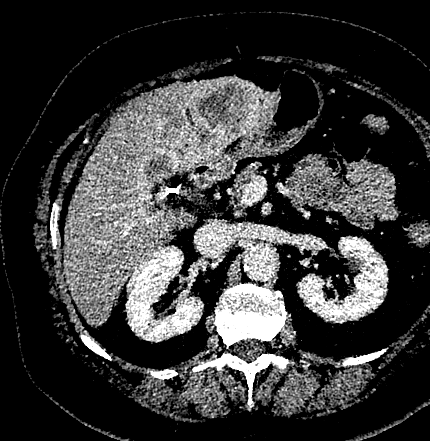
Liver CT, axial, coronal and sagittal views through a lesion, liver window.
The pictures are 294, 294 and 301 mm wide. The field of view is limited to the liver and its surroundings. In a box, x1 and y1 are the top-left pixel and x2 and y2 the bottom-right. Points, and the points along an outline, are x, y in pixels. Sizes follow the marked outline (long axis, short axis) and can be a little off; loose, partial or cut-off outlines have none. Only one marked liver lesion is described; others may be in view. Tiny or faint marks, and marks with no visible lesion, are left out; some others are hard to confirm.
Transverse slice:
Rounded hypoattenuating lesion in the liver, about 19 by 17 mm. It measures about 40 HU against about 70 HU in the liver around it. Its bounding box is x1=146 y1=156 x2=170 y2=182.
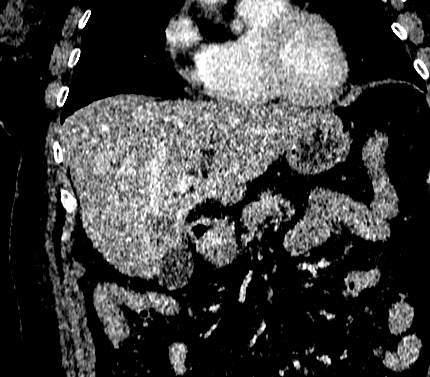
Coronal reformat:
20 by 17 mm. Its bounding box is x1=146 y1=217 x2=170 y2=245.
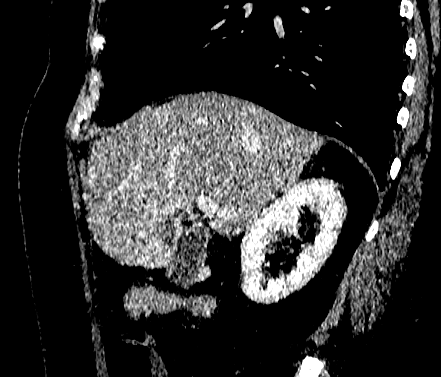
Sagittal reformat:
Position: (168, 228).
Impression: Rounded hypoattenuating lesion in the liver.